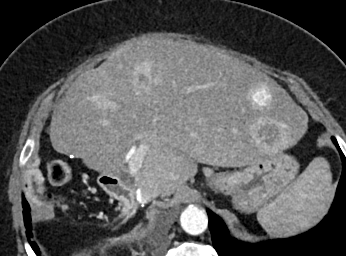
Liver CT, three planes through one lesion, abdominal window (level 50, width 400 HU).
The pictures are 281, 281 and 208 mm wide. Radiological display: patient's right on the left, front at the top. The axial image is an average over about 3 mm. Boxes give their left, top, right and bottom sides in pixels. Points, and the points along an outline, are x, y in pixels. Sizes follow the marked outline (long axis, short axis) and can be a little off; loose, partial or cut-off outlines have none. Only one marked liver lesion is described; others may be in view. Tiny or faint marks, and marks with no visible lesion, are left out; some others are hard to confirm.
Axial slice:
This slice shows a heterogeneous lesion in the liver, about 27 x 22 mm. It is heterogeneous, ranging from about 45 to 115 HU. Its bounding box is left=254, top=122, right=285, bottom=149.
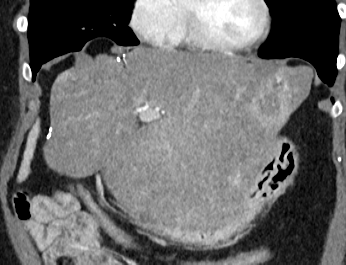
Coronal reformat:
It lies at (269, 103).
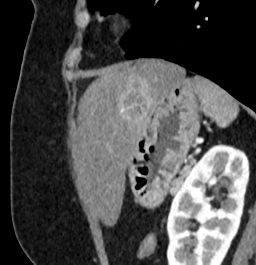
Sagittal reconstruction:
36 x 21 mm. It lies within left=123, top=78, right=148, bottom=120.
IMPRESSION: Heterogeneous lesion in the liver.